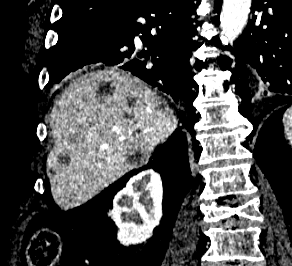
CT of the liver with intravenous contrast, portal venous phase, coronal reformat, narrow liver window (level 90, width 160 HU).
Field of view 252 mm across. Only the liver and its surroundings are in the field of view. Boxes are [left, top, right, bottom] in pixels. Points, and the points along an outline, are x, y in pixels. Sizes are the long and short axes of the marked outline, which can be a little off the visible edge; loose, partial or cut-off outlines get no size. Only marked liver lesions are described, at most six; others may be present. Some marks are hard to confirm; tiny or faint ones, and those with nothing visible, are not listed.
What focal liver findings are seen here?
There are eight marked areas on this plane; they are parts of seven liver lesions. (1) Hypoattenuating, poorly enhancing lesion, 18 x 17 mm, in the right lobe, outline 132,147 140,148 146,155 146,159 139,165 132,165 131,163 128,162 126,158 126,154 129,149. (2) Hypoattenuating, poorly enhancing lesion, in the right hepatic lobe, at (105, 89). (3) Poorly enhancing, hypoattenuating lesion, 13 x 11 mm, in the right liver lobe, outline 60,153 66,153 69,155 70,159 67,165 60,165 57,162 56,159. (4a) 11 x 10 mm rounded hypoattenuating, poorly enhancing part in the right hepatic lobe, outline 128,96 132,96 136,98 136,102 134,106 131,107 127,106 125,100 126,97. (5) Hypoattenuating lesion, in the right lobe, at (163, 106). Only its margin lies in this plane. (4b) 8 mm hypoattenuating part in the right lobe, outline 126,111 130,111 132,116 129,118 125,117 124,114.
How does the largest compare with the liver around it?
Lesion 1 measures about 60 HU against about 110 HU in the liver around it.